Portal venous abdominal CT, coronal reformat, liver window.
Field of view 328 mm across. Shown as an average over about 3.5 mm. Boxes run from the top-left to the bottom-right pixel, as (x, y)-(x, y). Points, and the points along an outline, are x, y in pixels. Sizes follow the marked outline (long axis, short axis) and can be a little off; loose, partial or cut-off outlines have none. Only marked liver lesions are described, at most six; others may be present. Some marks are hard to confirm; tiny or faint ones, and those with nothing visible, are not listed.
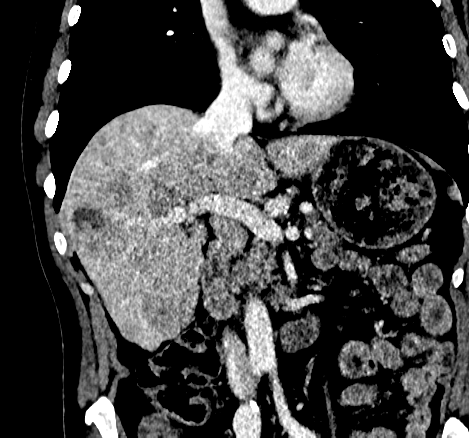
There are at least four marked areas on this plane; they are parts of at least two liver lesions. (1a) Lobulated hypoattenuating part mostly in the right hepatic lobe, at (157, 198). (1b) Hypoattenuating part in the right lobe, at (105, 237). (2) Faintly hypoattenuating mass, 32 by 23 mm, mostly in the right hepatic lobe, outline (160, 293) (174, 293) (175, 295) (183, 297) (188, 305) (188, 314) (185, 318) (181, 321) (168, 322) (167, 324) (160, 324) (159, 322) (151, 321) (144, 311) (144, 302) (147, 297) (152, 295) (159, 295). (1c) Mildly hypoattenuating part, in the liver, at (195, 155). Part 1a's attenuation is about 80 HU; the adjacent liver is about 100 HU. It could be a cluster of lesions or two adjacent lesions that have merged.